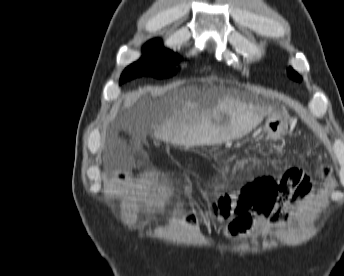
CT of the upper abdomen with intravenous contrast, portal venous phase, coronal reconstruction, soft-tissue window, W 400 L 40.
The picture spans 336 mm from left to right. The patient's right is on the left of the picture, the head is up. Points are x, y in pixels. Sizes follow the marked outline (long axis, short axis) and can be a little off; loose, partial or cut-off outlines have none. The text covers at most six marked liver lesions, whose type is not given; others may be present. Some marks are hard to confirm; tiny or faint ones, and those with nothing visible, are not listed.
This plane shows a poorly enhancing, hypoattenuating lesion in the left liver lobe, about 20 x 16 mm. It is hypoattenuating to the liver parenchyma by about 40 HU (40 versus 80 HU).